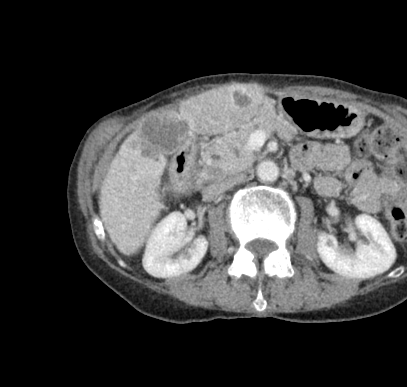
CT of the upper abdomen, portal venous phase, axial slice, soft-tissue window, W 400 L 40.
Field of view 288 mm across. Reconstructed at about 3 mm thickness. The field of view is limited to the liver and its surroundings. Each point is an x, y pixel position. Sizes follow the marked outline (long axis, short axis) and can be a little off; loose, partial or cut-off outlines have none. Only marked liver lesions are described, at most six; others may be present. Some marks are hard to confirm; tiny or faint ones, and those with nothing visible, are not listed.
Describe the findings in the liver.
Two marked liver lesions are seen on this slice. (1) 4.3 x 3.0 cm oval hypoattenuating lesion mostly in the right hepatic lobe, at (160, 134). (2) Poorly enhancing, hypoattenuating focal lesion, 1.3 x 1.0 cm, in the left lobe, at (241, 100).
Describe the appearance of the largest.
Lesion 1's attenuation is about 50 HU; the adjacent liver is about 130 HU. It enhances only in part, measuring from about 35 to 90 HU.